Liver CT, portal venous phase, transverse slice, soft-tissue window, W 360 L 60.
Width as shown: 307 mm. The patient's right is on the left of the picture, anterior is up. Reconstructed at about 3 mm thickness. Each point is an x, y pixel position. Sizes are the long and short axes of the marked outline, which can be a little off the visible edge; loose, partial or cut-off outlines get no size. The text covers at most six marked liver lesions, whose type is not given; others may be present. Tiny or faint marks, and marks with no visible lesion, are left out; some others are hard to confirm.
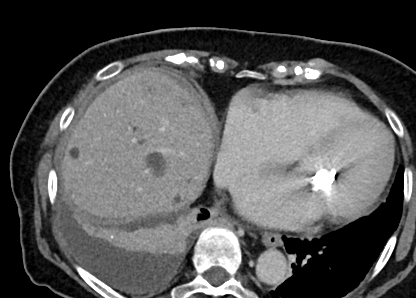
On this image: This slice shows three marked liver lesions. (1) 18 by 13 mm ovoid hypoattenuating focal lesion in the liver, at (155, 161). (2) Hypoattenuating focal lesion, 8 mm, in the right lobe, at (74, 152). (3) 6 mm hypoattenuating lesion in the liver, at (177, 199). Lesions 2 and 3 are too small to characterize. Lesion 1 measures about 15 HU against about 85 HU in the liver around it.
Summary: Three liver lesions, the largest 1.8 cm on this slice. All are hypoattenuating to the liver.